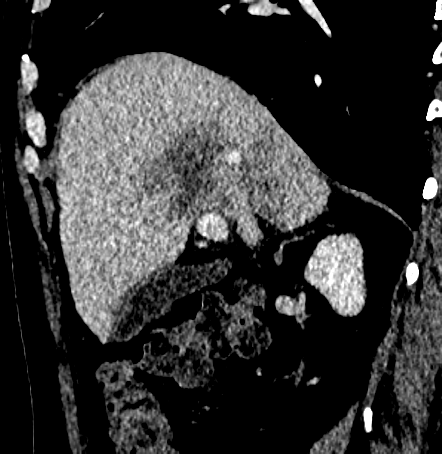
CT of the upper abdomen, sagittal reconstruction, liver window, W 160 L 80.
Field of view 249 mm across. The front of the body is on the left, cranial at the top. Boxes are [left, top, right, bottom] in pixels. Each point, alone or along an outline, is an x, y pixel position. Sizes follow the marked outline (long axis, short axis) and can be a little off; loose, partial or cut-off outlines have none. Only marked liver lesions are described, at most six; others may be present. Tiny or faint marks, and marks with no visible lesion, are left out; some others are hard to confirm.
{"findings": "A large hypoattenuating mass lesion is seen in the liver.", "appearance": "It measures about 65 HU against about 95 HU in the liver around it. Its attenuation is heterogeneous, from about 30 to 95 HU. Its outline is notched, as when neighboring lesions touch.", "position": "(191, 176).", "impression": "Large hypoattenuating mass lesion in the liver on this plane."}